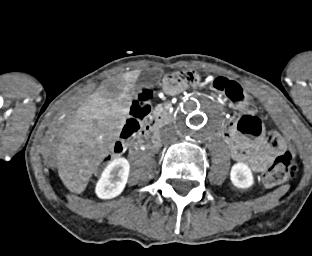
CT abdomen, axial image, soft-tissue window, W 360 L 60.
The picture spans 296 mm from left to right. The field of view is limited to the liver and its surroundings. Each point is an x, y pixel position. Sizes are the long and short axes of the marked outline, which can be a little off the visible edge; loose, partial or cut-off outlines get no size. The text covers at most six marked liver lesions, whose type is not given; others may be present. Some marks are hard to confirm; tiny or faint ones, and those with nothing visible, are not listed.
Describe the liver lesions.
This slice shows a hypoattenuating focal lesion mainly in the right lobe, about 26 x 21 mm.
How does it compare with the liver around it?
It is hypoattenuating to the liver parenchyma by about 25 HU (65 versus 90 HU).